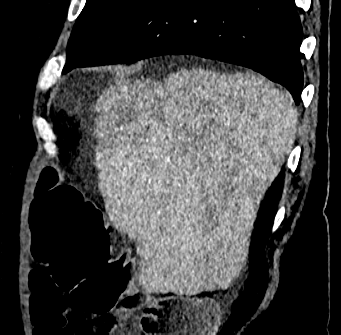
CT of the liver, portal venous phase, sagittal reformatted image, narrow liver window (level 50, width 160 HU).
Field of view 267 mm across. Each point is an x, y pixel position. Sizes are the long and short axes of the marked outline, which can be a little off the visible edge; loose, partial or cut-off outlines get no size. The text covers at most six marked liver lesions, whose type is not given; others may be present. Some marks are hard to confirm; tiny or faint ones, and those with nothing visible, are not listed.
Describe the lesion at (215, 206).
Slightly hypoattenuating mass lesion in the right liver lobe. It measures about 55 HU against about 70 HU in the liver around it.
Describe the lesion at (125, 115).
Faintly hypoattenuating mass lesion in the right liver lobe. This plane passes near its edge. It measures about 50 HU against about 65 HU in the liver around it. Its outline is notched, as when neighboring lesions touch.